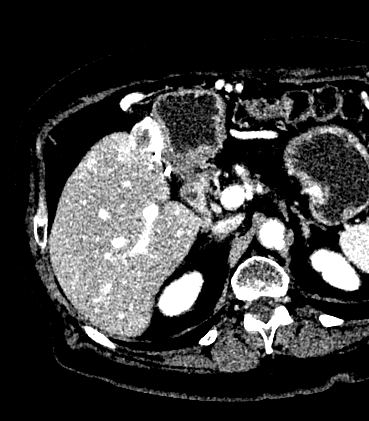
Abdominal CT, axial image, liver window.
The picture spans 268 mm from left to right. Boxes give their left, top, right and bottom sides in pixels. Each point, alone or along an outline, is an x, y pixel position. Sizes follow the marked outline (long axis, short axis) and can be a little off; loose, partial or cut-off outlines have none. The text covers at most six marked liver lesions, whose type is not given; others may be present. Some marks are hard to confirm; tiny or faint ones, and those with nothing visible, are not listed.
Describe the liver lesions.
There is an almost isoattenuating focal lesion in the liver.
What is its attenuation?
It measures about 100 HU against about 95 HU in the liver around it.
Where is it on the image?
Position: (146, 135).